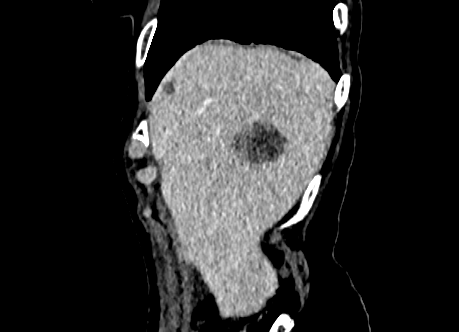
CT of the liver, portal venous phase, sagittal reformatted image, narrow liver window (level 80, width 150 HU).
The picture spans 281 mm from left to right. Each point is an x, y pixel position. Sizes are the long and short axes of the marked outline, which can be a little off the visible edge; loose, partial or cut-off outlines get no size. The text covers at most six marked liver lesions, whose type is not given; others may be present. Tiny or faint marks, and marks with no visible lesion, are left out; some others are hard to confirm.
Two focal liver lesions are marked on this plane. (1) Hypoattenuating, poorly enhancing mass, 3.4 x 2.7 cm, in the right hepatic lobe, at (256, 143). (2) Hypoattenuating focal lesion, 0.8 cm, in the right lobe, at (169, 87). At this size, lesion 2 is too small to characterize. Lesion 1 is hypoattenuating to the liver parenchyma by about 50 HU (50 versus 100 HU).